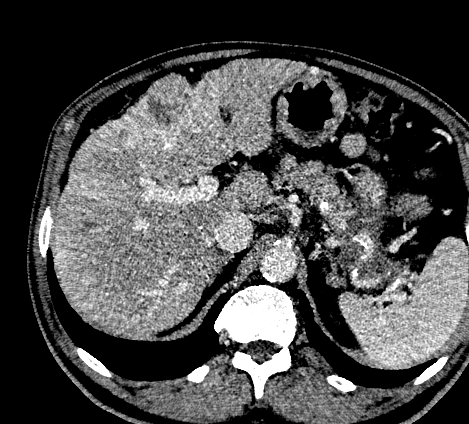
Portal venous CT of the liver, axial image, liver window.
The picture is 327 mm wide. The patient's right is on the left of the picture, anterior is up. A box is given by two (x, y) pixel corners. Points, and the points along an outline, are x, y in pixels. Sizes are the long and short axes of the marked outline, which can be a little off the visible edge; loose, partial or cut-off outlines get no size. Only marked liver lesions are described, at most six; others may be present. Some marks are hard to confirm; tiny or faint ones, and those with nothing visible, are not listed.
Description: This slice shows at least four marked areas, which belong to at least three liver lesions. (1) 3.7 x 2.7 cm hypoattenuating lesion in the liver, outline (173, 74) (179, 75) (186, 80) (189, 87) (190, 97) (182, 113) (172, 123) (166, 125) (156, 122) (149, 115) (147, 102) (153, 86) (159, 80). (2a) Faintly hypoattenuating part, in the right lobe, at (105, 159). (2b) 0.9 x 0.7 cm hypoattenuating part in the right lobe, outline (120, 130) (123, 130) (126, 134) (123, 140) (119, 142) (116, 140) (115, 135). (3) Hypoattenuating lesion, in the right hepatic lobe, at (86, 224). Lesion 1's attenuation is about 75 HU; the adjacent liver is about 100 HU. It enhances only in part, measuring from about 35 to 105 HU.
IMPRESSION: Multiple liver lesions. All are hypoattenuating to the liver.